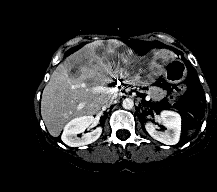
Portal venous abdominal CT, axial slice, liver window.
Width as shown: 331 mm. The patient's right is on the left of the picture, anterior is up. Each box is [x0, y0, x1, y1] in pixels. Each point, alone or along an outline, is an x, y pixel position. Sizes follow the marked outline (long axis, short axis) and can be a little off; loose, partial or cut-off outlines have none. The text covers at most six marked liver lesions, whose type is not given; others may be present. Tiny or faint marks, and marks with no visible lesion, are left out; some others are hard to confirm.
FINDINGS: This slice shows two marked areas that join into one lesion outside it. (1a) Large lobulated hypoattenuating part, mainly in the left lobe, at (120, 58). (1b) Lobulated hypoattenuating part in the liver, at (81, 59). Part 1a measures about 75 HU against about 100 HU in the liver around it. Its outline is notched, as when neighboring lesions touch.